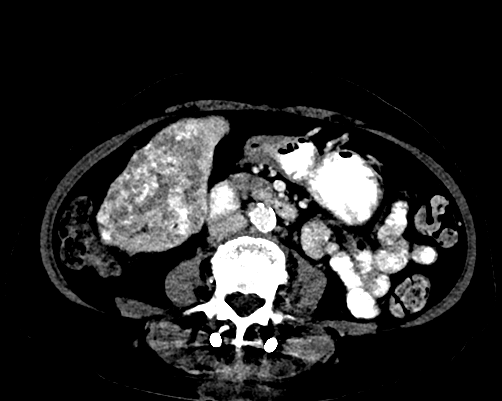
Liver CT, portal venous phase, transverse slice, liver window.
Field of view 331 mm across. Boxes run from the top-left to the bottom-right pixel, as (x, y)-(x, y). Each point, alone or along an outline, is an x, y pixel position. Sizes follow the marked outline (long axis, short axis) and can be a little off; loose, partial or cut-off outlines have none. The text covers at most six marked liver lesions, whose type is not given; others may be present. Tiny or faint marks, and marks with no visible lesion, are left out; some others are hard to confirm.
- Findings: This slice shows a large mass lesion mostly in the right hepatic lobe, subcapsular.
- Appearance: It enhances unevenly, from about 80 to 170 HU.
- Position: (162, 195).
- Impression: Large mass lesion mostly in the right hepatic lobe.